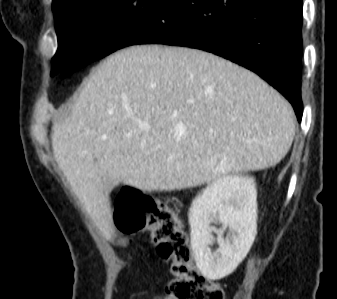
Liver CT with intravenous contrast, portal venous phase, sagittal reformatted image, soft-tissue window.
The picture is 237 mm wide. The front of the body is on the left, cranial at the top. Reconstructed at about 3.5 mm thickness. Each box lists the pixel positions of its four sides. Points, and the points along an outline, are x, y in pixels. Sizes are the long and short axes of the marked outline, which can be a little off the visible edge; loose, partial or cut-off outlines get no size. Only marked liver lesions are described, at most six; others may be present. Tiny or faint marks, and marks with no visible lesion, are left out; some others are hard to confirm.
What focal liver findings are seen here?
A hyperattenuating lesion is seen in the right liver lobe.
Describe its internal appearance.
Its attenuation is about 140 HU; the adjacent liver is about 115 HU.
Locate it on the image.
It lies at (220, 162).